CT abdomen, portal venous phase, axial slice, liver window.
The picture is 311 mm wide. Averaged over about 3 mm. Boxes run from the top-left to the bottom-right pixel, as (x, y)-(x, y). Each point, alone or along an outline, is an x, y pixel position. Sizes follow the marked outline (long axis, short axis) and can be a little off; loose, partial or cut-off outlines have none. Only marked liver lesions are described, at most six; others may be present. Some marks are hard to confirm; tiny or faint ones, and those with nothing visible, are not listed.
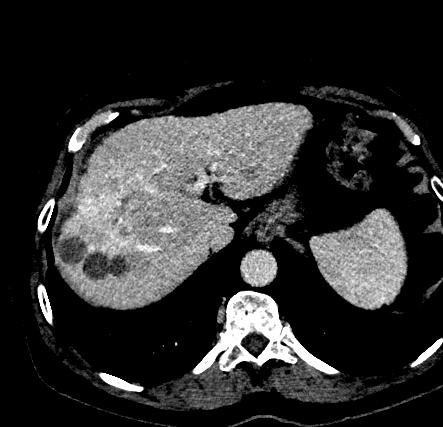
- Findings: Three focal liver lesions are marked on this slice. (1) Lobulated poorly enhancing, hypoattenuating lesion in the right liver lobe, 53 x 20 mm overall, outline (67, 236) (80, 237) (85, 242) (87, 251) (89, 253) (100, 252) (109, 256) (123, 256) (128, 264) (128, 269) (119, 275) (108, 274) (98, 279) (89, 277) (84, 272) (80, 262) (68, 263) (64, 262) (59, 257) (57, 253) (57, 244) (61, 239). (2) Faintly hypoattenuating lesion in the right lobe, at (113, 184). It is larger on the slices below. (3) Hypoattenuating lesion, 8 mm, in the left liver lobe, outline (249, 168) (254, 169) (254, 174) (250, 177) (246, 176) (245, 174) (245, 171). At this size, lesion 3 is too small to characterize.
- Appearance: Lesion 1 is hypoattenuating to the liver parenchyma by about 65 HU (55 versus 120 HU). It could be a cluster of lesions or two adjacent lesions that have merged. Its margin is well defined.
- Impression: Three liver lesions in both lobes, the largest 5.3 cm on this slice. All are hypoattenuating to the liver.